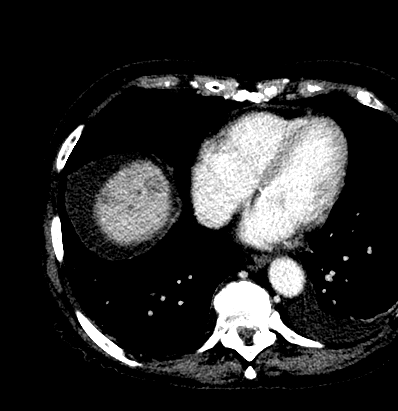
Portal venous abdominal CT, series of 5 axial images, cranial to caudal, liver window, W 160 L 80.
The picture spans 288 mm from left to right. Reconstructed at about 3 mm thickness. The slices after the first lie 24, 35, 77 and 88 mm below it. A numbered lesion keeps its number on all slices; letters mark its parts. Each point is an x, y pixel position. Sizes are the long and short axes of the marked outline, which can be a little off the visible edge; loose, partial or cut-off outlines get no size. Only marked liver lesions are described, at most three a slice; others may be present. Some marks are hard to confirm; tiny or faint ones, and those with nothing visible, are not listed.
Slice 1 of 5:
(1) Rounded hypoattenuating lesion in the liver, about 14 by 13 mm. Its attenuation is about 80 HU; the adjacent liver is about 100 HU. It lies at (153, 184).
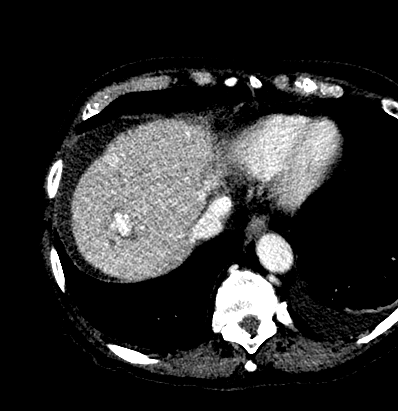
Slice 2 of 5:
(2) Lesion with heterogeneous contrast enhancement in the right lobe. It lies at (119, 227).
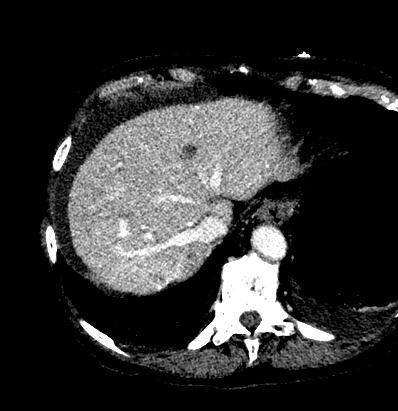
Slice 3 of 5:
(3) This slice shows a hypoattenuating lesion in the liver, about 9 mm. It is too small to characterize. Location on the image: (190, 149).
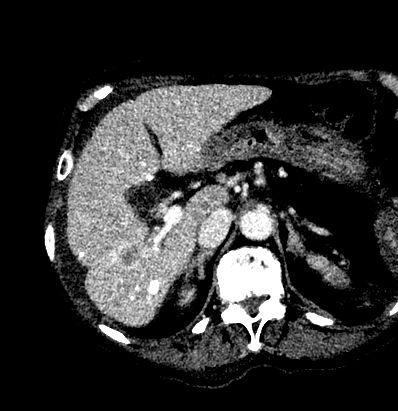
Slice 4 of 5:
Two marked liver lesions are seen on this slice. (4) Hypoattenuating lesion in the right liver lobe, at (129, 255). It is larger on the slices below. (5) Hyperattenuating lesion, 9 by 6 mm, in the right liver lobe, posteriorly, at (153, 285). Lesion 5 is too small to characterize. Lesion 4 is hypoattenuating to the liver parenchyma by about 35 HU (75 versus 110 HU).
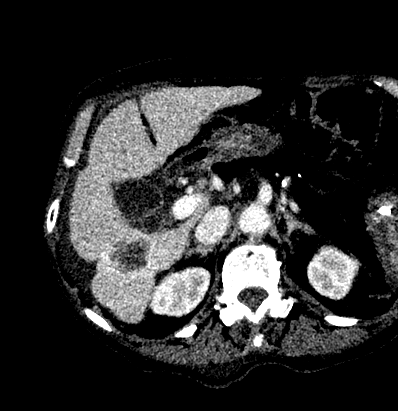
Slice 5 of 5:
(4) A hypoattenuating, poorly enhancing lesion is seen in the right liver lobe; it measures about 28 by 23 mm on this slice. Its attenuation is about 50 HU; the adjacent liver is about 110 HU.
Impression: Five marked liver lesions are seen on these slices. The largest spans 27 mm transverse, 23 mm anteroposterior and 25 mm craniocaudal, volume about 8.1 mL.